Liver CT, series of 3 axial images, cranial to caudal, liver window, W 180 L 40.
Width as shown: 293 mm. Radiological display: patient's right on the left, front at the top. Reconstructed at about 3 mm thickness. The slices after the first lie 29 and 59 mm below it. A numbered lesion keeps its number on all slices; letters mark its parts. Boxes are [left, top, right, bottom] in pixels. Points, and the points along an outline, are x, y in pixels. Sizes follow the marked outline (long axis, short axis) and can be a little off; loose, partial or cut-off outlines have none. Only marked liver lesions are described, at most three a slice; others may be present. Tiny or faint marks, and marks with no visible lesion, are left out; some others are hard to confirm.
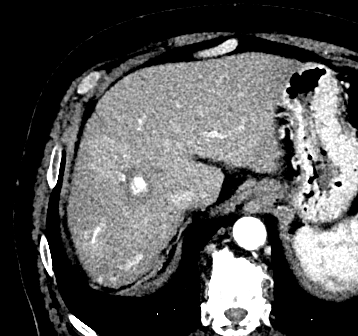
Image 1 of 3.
(1) A heterogeneous mass is seen in the right liver lobe. Position: (139, 189).
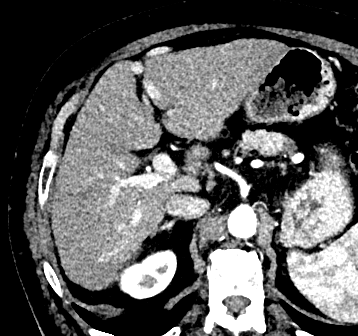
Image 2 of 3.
No marked lesion here.
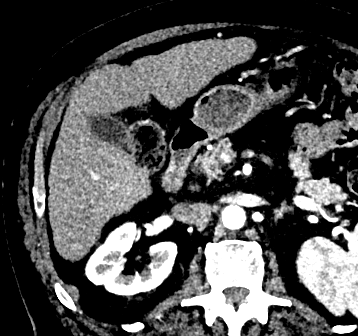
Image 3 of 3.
No marked lesion here.
Impression: The scan holds one marked liver lesion in the right lobe.